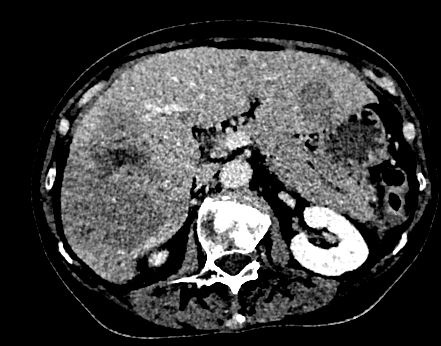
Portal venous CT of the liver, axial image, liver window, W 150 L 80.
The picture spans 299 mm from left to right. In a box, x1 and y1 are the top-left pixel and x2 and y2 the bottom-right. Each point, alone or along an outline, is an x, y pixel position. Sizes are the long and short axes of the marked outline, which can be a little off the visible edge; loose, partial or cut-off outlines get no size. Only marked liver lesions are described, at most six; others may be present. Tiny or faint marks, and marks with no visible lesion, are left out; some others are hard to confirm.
This slice shows at least three marked liver lesions. (1) Large hypoattenuating mass mainly in the right lobe, at (128, 209). (2) 34 by 26 mm ovoid hypoattenuating lesion in the left lobe, within x1=299 y1=80 x2=337 y2=126. (3) Hypoattenuating lesion, 9 mm, in the left hepatic lobe, within x1=236 y1=54 x2=247 y2=66. Lesion 1's attenuation is about 65 HU; the adjacent liver is about 90 HU. Its outline is notched, as when neighboring lesions touch.